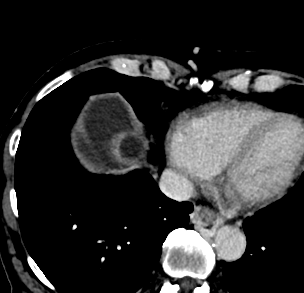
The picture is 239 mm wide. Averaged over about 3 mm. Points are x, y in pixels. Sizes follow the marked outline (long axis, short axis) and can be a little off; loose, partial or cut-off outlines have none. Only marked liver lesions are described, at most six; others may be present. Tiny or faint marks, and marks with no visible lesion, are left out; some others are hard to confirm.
Liver CT with intravenous contrast, portal venous phase, axial image, liver window, W 200 L 80.
There is a rounded focal lesion in the liver. This slice passes near its upper end. Position: (131, 147).